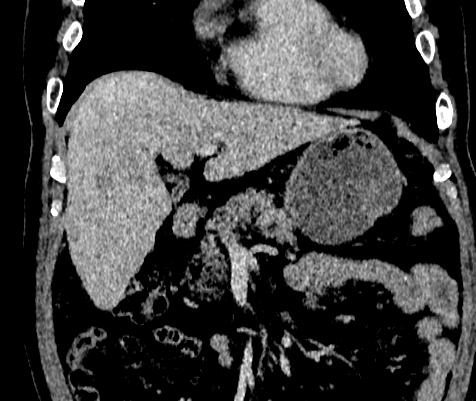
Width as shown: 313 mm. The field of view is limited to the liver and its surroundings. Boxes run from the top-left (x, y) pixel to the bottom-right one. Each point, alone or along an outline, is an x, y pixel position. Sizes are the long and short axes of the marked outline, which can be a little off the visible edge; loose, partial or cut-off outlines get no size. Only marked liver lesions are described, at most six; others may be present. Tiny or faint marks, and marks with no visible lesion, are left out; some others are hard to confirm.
Abdominal CT, coronal reformat, liver window.
Findings: Faintly hypoattenuating mass lesion in the right liver lobe. It is hypoattenuating to the liver parenchyma by about 15 HU (70 versus 85 HU). Its outline is notched, as when neighboring lesions touch. Position: (126, 167).
Impression: Faintly hypoattenuating mass lesion in the right liver lobe.